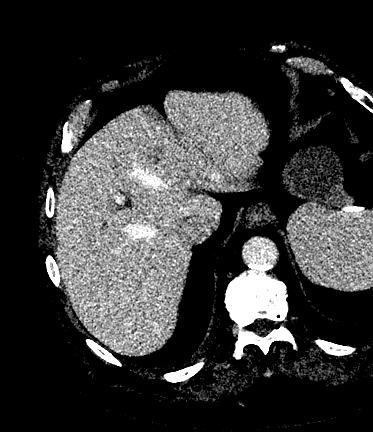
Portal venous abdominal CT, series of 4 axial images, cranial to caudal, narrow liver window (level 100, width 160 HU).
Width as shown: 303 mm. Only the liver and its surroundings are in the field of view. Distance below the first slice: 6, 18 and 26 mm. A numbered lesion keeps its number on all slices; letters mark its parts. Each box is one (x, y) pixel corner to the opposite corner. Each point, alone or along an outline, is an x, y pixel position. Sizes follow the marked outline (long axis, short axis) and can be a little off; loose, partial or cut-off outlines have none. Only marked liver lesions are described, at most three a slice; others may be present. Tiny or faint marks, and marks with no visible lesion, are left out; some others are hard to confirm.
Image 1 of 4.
(1) A hypoattenuating focal lesion is seen in the liver, subcapsular. Its attenuation is about 80 HU; the adjacent liver is about 115 HU. Position: (149, 111).
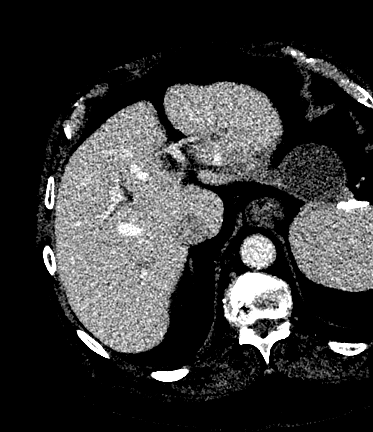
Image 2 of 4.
(2) There is a hypoattenuating, poorly enhancing mass lesion in the left liver lobe, measuring about 57 x 47 mm. It is hypoattenuating to the liver parenchyma by about 70 HU (50 versus 120 HU). Position: (279, 144) to (345, 203).
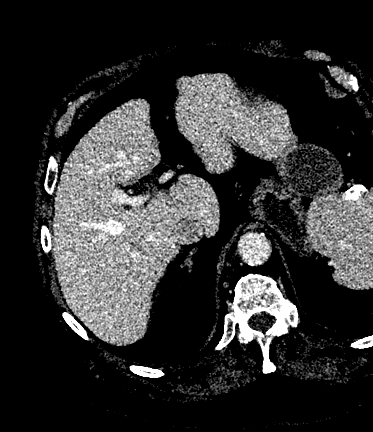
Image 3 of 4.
(2) There is a poorly enhancing, hypoattenuating lesion in the left liver lobe, measuring about 52 x 41 mm. It is hypoattenuating to the liver parenchyma by about 75 HU (45 versus 120 HU). Position: (279, 144) to (340, 194).
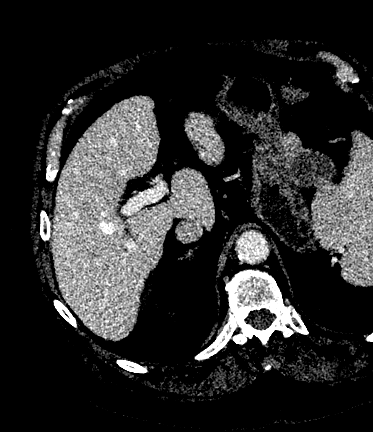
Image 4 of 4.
(2) This slice shows a poorly enhancing, hypoattenuating mass lesion in the left hepatic lobe, subcapsular, about 37 x 29 mm. It measures about 55 HU against about 120 HU in the liver around it. Its bounding box is (288, 151) to (331, 186).
Conclusion: The scan holds two marked liver lesions.